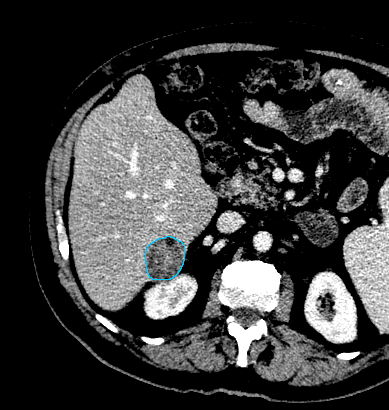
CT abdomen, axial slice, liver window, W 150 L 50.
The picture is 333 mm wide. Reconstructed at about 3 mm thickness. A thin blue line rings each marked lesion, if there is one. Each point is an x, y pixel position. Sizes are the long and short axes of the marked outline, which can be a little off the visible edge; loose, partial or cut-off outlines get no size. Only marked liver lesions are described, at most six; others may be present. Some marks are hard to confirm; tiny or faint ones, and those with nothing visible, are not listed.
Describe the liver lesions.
This slice shows a rounded hypoattenuating mass in the right hepatic lobe, subcapsular, about 3.9 x 3.3 cm.
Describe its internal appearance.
It measures about 35 HU against about 75 HU in the liver around it.